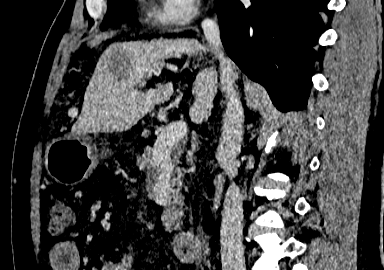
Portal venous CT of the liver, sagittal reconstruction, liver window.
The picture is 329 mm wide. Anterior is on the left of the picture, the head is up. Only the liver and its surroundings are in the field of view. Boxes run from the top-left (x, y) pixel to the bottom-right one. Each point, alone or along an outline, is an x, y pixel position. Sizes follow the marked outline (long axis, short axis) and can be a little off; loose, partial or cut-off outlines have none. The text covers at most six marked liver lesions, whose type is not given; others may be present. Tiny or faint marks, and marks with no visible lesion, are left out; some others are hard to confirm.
{"findings": "This plane shows a poorly enhancing, hypoattenuating mass lesion in the left lobe, about 3.0 x 2.4 cm.", "appearance": "It is hypoattenuating to the liver parenchyma by about 35 HU (50 versus 85 HU).", "position": "Its bounding box is (105, 47) to (132, 81).", "impression": "Poorly enhancing, hypoattenuating mass lesion, 3.0 cm, in the left lobe."}